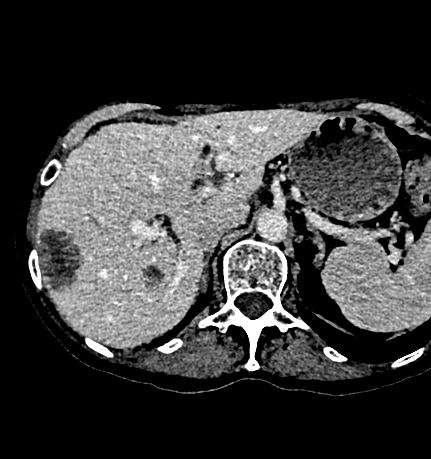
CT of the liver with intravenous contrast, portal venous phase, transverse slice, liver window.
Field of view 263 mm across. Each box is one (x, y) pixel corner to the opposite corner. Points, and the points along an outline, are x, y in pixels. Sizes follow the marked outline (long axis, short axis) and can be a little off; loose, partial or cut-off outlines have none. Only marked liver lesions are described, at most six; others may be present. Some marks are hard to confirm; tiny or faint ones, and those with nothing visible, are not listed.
{"findings": "Two marked liver lesions are seen on this slice. (1) Ovoid hypoattenuating, poorly enhancing lesion, 3.7 x 2.5 cm, in the right liver lobe, within (38, 230) to (80, 289). (2) 1.4 x 1.2 cm hypoattenuating, poorly enhancing focal lesion in the right hepatic lobe, within (144, 266) to (162, 288).", "appearance": "Lesion 1 is hypoattenuating to the liver parenchyma by about 55 HU (45 versus 100 HU).", "impression": "Two liver lesions in the right lobe, the largest 3.7 cm on this slice."}